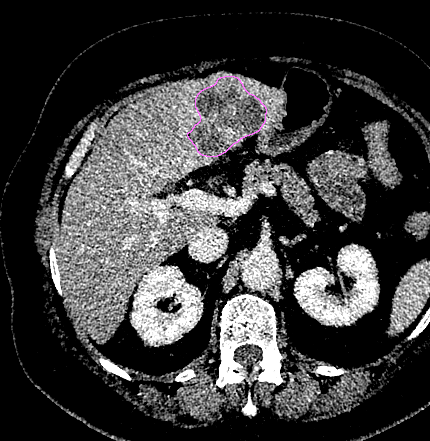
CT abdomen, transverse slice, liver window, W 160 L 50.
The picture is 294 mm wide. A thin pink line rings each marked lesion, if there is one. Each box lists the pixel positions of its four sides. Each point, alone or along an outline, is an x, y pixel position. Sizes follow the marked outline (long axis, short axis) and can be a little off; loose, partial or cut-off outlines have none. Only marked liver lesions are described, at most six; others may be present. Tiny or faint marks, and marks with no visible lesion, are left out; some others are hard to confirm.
{"findings": "This slice shows a hypoattenuating mass lesion in the left liver lobe, about 57 x 48 mm.", "appearance": "Its attenuation is about 40 HU; the adjacent liver is about 70 HU.", "impression": "Hypoattenuating mass lesion in the left liver lobe, up to 5.7 cm here."}